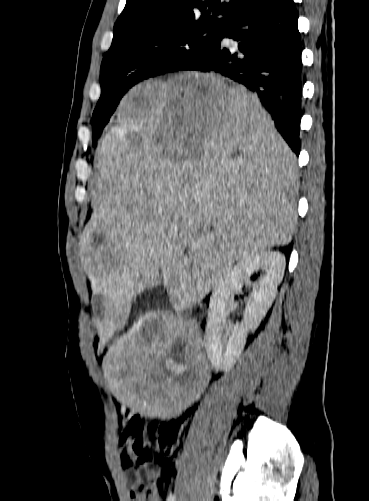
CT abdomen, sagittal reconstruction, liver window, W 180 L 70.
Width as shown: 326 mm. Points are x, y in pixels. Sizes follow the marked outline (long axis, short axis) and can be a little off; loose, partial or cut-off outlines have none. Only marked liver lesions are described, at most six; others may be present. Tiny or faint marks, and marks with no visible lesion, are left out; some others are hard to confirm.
There are at least seven marked areas on this plane; they are parts of at least six liver lesions. (1a) Large lobulated slightly hypoattenuating part, in the liver, at (191, 107). (2) Large lesion mainly in the right lobe, at (162, 376). (3) Hypoattenuating mass lesion in the liver, at (109, 257). (4) Slightly hypoattenuating focal lesion in the liver, at (143, 216). (1b) 19 x 15 mm faintly hypoattenuating part in the liver, at (133, 138). (5) Hypoattenuating focal lesion, 20 x 10 mm, in the liver, at (100, 302). Part 1a measures about 65 HU against about 80 HU in the liver around it. It could be a cluster of lesions or two adjacent lesions that have merged.